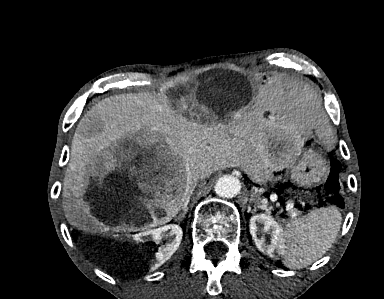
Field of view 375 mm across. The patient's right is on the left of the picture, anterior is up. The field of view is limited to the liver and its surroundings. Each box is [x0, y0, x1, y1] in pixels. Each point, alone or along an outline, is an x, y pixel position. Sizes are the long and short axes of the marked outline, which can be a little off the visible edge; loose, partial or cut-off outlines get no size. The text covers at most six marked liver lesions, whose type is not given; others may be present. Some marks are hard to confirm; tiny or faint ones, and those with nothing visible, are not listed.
Liver CT with intravenous contrast, portal venous phase, axial slice, liver window.
There are four marked areas on this slice; they are parts of three liver lesions. (1a) 106 by 91 mm rounded hypoattenuating part mostly in the right hepatic lobe, outline 143,128 164,135 169,148 182,159 185,170 183,193 177,202 170,204 166,208 166,214 163,217 154,217 148,224 140,227 126,224 107,225 90,213 89,207 83,199 89,178 86,168 93,157 111,143 129,133. (2) Poorly enhancing, hypoattenuating lesion, 86 by 56 mm, in the left lobe, outline 215,66 230,67 242,72 247,77 253,89 251,100 247,105 233,111 228,121 210,124 188,118 183,115 181,107 174,108 172,106 166,94 168,88 179,83 194,80 204,70. (3) Hypoattenuating mass, in the left hepatic lobe, at (279, 144). (1b) Ovoid faintly hypoattenuating part, 24 by 18 mm, in the right lobe, outline 93,116 100,119 102,128 99,132 91,136 84,136 80,132 80,128 87,119. Part 1a's attenuation is about 55 HU; the adjacent liver is about 100 HU. It is partially enhancing, ranging from about 20 to 90 HU.